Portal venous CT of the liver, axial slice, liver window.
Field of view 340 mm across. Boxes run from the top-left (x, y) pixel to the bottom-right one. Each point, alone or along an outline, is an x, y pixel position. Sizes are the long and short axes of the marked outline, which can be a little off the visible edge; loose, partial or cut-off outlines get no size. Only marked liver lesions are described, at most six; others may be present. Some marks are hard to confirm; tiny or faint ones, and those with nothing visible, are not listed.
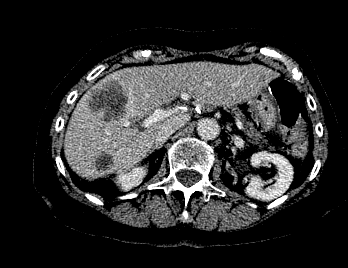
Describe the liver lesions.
Three marked liver lesions are seen on this slice. (1) 4.1 x 3.9 cm round hypoattenuating, poorly enhancing lesion mainly in the right lobe, within (88, 81) to (127, 121). (2) 2.0 x 1.7 cm hypoattenuating, poorly enhancing lesion in the right lobe, within (94, 153) to (112, 170). (3) Faintly hypoattenuating lesion, in the left lobe, at (263, 79).
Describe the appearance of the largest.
Lesion 1's attenuation is about 50 HU; the adjacent liver is about 95 HU.